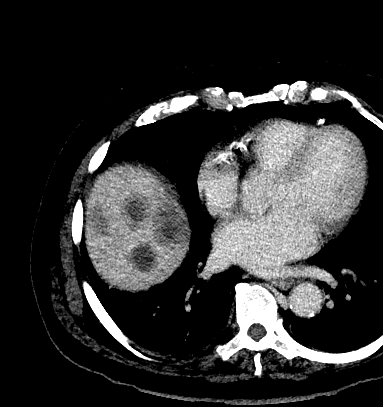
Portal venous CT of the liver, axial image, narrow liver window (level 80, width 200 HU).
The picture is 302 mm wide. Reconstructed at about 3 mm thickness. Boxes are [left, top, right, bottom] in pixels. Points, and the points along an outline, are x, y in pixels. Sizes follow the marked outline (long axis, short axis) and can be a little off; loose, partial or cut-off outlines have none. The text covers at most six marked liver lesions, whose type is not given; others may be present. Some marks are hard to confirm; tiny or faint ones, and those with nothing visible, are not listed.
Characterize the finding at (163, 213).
Large lobulated hypoattenuating mass lesion mostly in the right hepatic lobe, abutting the liver capsule. It is hypoattenuating to the liver parenchyma by about 40 HU (60 versus 100 HU). It is partially enhancing, ranging from about 30 to 90 HU. It may consist of adjoining lesions.
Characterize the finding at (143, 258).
Round hypoattenuating, poorly enhancing lesion in the right hepatic lobe, about 23 x 22 mm. It measures about 35 HU against about 100 HU in the liver around it.
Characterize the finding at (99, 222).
Ovoid hypoattenuating lesion in the right lobe, about 26 x 18 mm. It is hypoattenuating to the liver parenchyma by about 30 HU (70 versus 100 HU).